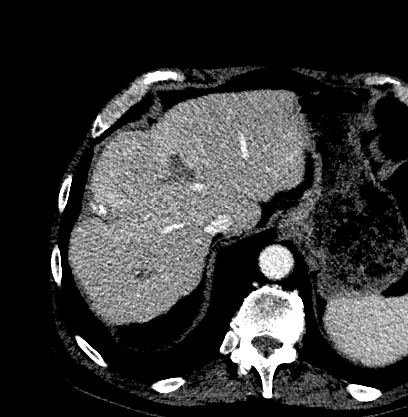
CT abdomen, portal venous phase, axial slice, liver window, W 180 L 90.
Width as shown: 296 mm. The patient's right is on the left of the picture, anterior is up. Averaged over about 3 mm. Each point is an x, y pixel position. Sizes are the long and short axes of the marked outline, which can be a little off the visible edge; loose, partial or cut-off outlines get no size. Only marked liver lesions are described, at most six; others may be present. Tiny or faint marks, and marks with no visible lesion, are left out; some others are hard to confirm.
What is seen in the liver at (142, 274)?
Hypoattenuating focal lesion in the right lobe, toward the back, about 0.7 cm.
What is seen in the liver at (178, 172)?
Hypoattenuating lesion in the liver. It is larger on the slices above. Its attenuation is about 65 HU; the adjacent liver is about 105 HU.
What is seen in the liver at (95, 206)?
Slightly hyperattenuating focal lesion in the right hepatic lobe. It measures about 120 HU against about 105 HU in the liver around it.